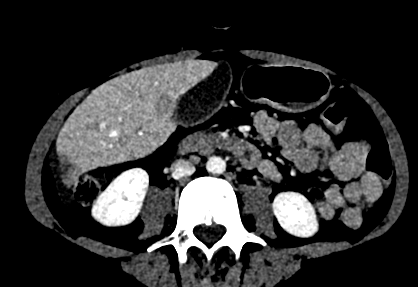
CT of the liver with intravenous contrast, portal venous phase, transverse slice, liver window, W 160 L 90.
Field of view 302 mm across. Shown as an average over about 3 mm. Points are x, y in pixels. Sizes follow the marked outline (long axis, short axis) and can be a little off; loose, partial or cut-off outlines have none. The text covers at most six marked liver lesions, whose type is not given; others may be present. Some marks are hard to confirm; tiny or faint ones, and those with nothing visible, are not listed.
Two focal liver lesions are marked on this slice. (1) Mildly hypoattenuating lesion, 13 by 12 mm, in the liver, at (164, 104). (2) 10 by 9 mm rounded hypoattenuating, poorly enhancing lesion in the right liver lobe, at (66, 166). Lesion 1's attenuation is about 90 HU; the adjacent liver is about 105 HU.